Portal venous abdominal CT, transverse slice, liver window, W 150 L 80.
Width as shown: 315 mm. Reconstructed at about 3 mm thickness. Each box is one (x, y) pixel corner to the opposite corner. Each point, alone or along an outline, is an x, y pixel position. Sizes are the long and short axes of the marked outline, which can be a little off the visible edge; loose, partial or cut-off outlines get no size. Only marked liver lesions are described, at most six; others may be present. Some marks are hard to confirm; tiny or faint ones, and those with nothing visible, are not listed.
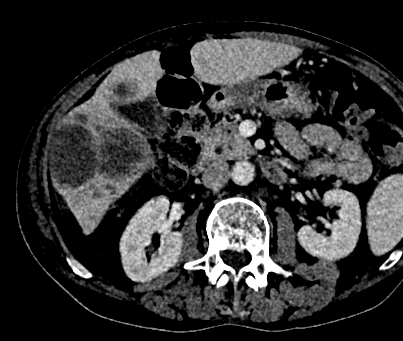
Findings: At least two marked liver lesions are seen on this slice. (1) Large hypoattenuating, poorly enhancing mass, in the right lobe, at (73, 153). This slice passes near its lower end. (2) Poorly enhancing, hypoattenuating lesion in the right liver lobe, toward the front, at (123, 90). This slice passes near its lower end. Lesion 1's attenuation is about 35 HU; the adjacent liver is about 80 HU.
Summary: Multiple liver lesions in the right lobe.